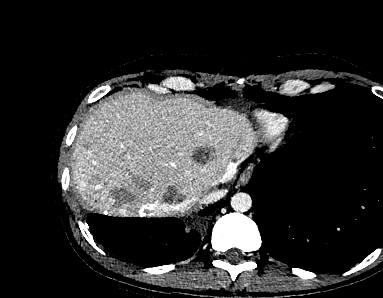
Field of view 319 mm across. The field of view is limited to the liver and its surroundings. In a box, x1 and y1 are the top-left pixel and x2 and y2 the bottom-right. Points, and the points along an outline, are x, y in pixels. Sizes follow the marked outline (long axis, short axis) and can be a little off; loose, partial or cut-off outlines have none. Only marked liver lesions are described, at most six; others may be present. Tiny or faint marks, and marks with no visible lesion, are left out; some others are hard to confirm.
Portal venous CT of the liver, transverse slice, liver window, W 150 L 70.
FINDINGS: Three focal liver lesions are marked on this slice. (1) Hypoattenuating mass in the right hepatic lobe, posteriorly, at (130, 198). (2) 2.2 x 1.6 cm hypoattenuating, poorly enhancing lesion in the liver, within x1=192 y1=146 x2=217 y2=164. (3) Hypoattenuating, poorly enhancing lesion, 1.9 x 1.6 cm, in the right liver lobe, posteriorly, within x1=162 y1=185 x2=184 y2=203. Lesion 1 measures about 70 HU against about 90 HU in the liver around it. It could be a cluster of lesions or two adjacent lesions that have merged.
IMPRESSION: Three liver lesions on this slice. All are hypoattenuating to the liver.